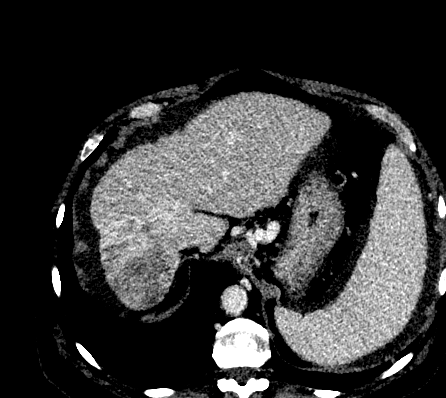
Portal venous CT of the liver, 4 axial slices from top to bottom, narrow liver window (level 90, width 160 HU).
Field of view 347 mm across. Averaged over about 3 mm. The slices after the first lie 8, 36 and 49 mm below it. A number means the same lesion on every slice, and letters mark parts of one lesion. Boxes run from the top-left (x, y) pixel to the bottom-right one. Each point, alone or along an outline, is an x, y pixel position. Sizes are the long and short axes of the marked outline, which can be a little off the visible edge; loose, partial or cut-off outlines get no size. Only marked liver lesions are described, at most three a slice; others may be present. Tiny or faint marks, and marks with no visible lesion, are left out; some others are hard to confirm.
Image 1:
(1) Large hypoattenuating mass lesion mainly in the right lobe. Its attenuation is about 90 HU; the adjacent liver is about 115 HU. It lies at (141, 270).
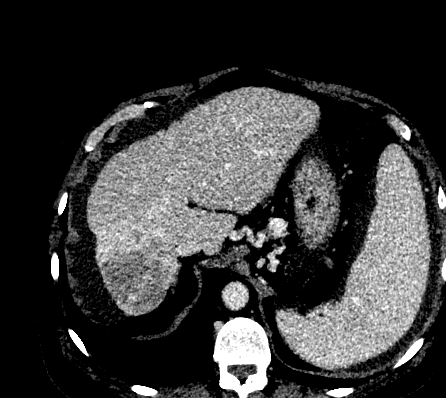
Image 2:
(1) Rounded hypoattenuating mass lesion in the right lobe, posteriorly, about 5.6 x 5.3 cm. Its attenuation is about 85 HU; the adjacent liver is about 115 HU. Its bounding box is (102, 238) to (171, 306).
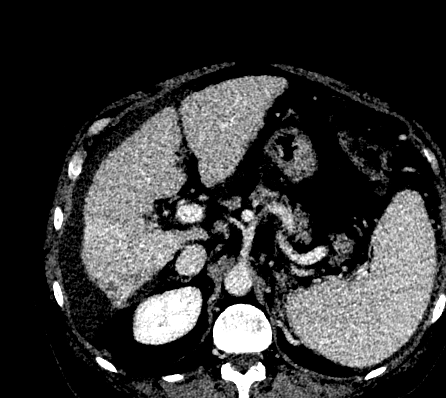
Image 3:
(1) This slice shows a hypoattenuating lesion in the right hepatic lobe, posteriorly. This slice passes near its lower end. It measures about 75 HU against about 105 HU in the liver around it. It lies at (113, 289).
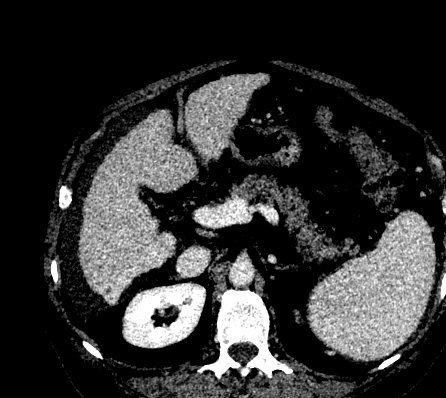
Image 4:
(2) There is a hypoattenuating lesion in the right liver lobe, toward the back, measuring about 0.3 cm. It is too small to characterize. It lies within (106, 289) to (109, 292).
Impression: Two marked liver lesions are seen on these slices in the right lobe.